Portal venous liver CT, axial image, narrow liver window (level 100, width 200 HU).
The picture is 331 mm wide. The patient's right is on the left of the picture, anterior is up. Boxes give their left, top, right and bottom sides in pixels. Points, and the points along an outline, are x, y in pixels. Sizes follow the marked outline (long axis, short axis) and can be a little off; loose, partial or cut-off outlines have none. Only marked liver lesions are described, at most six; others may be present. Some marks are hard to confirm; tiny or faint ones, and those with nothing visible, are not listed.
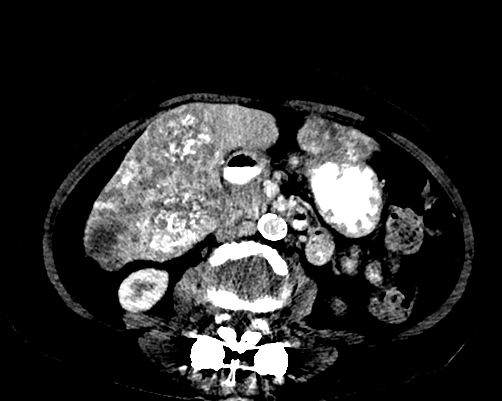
This slice shows two marked liver lesions. (1) Large heterogeneously enhancing mass lesion mainly in the right lobe, subcapsular, at (164, 197). (2) Hypoattenuating lesion in the left liver lobe, at (321, 134). Lesion 1's values run from about 60 to 190 HU.